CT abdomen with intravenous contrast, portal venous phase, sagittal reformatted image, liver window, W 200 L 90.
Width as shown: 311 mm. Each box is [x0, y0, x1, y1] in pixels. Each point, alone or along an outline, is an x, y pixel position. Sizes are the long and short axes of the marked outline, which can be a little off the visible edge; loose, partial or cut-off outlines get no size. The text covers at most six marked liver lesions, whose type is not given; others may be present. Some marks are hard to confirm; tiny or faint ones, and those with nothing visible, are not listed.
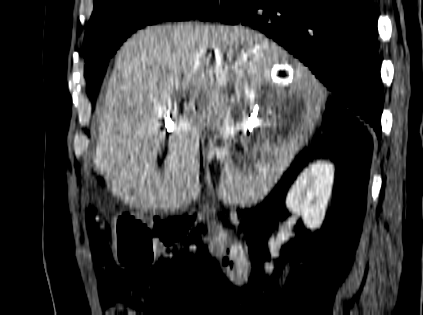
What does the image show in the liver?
This plane shows three marked areas, which belong to two liver lesions. (1a) Large heterogeneous part in the right hepatic lobe, abutting the liver capsule, at (271, 124). (2) Hypoattenuating lesion, in the liver, at (196, 96). (1b) Oval hypoattenuating, poorly enhancing part, 10 by 7 mm, in the right hepatic lobe, within [225, 86, 234, 97].
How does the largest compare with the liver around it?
Part 1a is heterogeneous, ranging from about 35 to 175 HU. Its outline is notched, as when neighboring lesions touch. A markedly hyperattenuating focus of over 1000 HU lies within it at (252, 120).